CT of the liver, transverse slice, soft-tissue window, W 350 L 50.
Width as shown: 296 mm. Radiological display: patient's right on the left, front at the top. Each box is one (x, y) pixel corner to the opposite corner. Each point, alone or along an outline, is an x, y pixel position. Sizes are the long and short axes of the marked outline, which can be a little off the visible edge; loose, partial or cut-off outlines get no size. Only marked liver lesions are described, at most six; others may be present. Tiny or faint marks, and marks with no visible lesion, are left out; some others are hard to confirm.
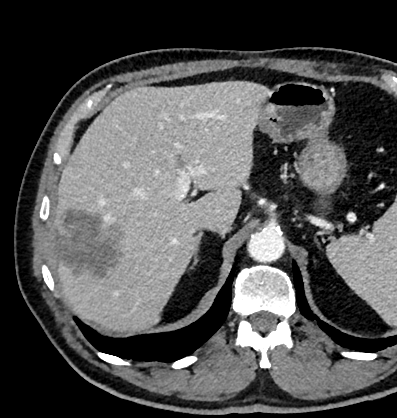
Description: This slice shows a rounded hypoattenuating lesion in the right hepatic lobe, about 5.8 x 5.2 cm. Its attenuation is about 45 HU; the adjacent liver is about 95 HU. It lies within (53, 209) to (122, 278).
Conclusion: Rounded hypoattenuating lesion in the right hepatic lobe, up to 5.8 cm here.